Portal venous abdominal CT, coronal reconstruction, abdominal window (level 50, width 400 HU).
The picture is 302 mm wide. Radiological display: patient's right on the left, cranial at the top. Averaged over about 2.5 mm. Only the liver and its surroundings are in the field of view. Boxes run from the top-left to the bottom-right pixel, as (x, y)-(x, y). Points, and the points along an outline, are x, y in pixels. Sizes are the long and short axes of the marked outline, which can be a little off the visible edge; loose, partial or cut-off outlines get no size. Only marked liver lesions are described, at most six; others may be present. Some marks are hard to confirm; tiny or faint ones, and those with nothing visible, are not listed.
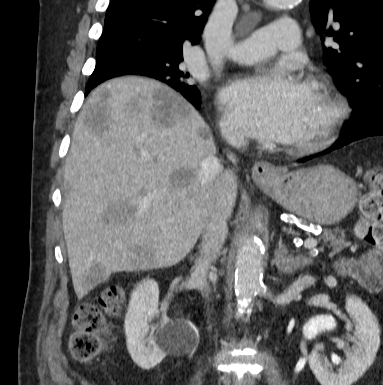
- Findings: There are at least seven marked areas on this plane; they are parts of at least five liver lesions. (1a) Lobulated hypoattenuating, poorly enhancing part mainly in the right lobe, abutting the liver capsule, 52 by 34 mm overall, outline (161, 85) (168, 87) (169, 89) (180, 95) (190, 105) (192, 109) (190, 116) (182, 119) (181, 121) (177, 122) (170, 127) (157, 127) (149, 117) (147, 109) (145, 107) (141, 112) (130, 112) (127, 109) (127, 103) (129, 99) (133, 96) (147, 96) (156, 87). (1b) 40 by 25 mm ovoid hypoattenuating, poorly enhancing part in the right hepatic lobe, outline (102, 87) (106, 87) (110, 91) (109, 102) (113, 109) (113, 121) (104, 135) (97, 136) (88, 132) (84, 127) (83, 114) (89, 101). (2a) Hypoattenuating part, in the right liver lobe, at (119, 213). Only its margin lies in this plane. (2b) Hypoattenuating part, in the right lobe, at (141, 255). This plane passes near its edge. (3) Oval hypoattenuating, poorly enhancing lesion, 24 by 16 mm, in the right hepatic lobe, abutting the liver capsule, outline (93, 264) (100, 264) (104, 266) (107, 271) (107, 278) (100, 283) (92, 285) (91, 287) (85, 287) (80, 282) (81, 275) (83, 271). (4) Hypoattenuating, poorly enhancing focal lesion, 22 by 17 mm, in the liver, outline (179, 167) (189, 167) (194, 171) (194, 176) (191, 183) (187, 187) (176, 189) (171, 187) (170, 175) (174, 170) (178, 169).
- Appearance: Part 1a's attenuation is about 55 HU; the adjacent liver is about 100 HU. It could be a cluster of lesions or two adjacent lesions that have merged.
- Impression: Multiple liver lesions, up to 5.2 cm here. All are hypoattenuating to the liver.